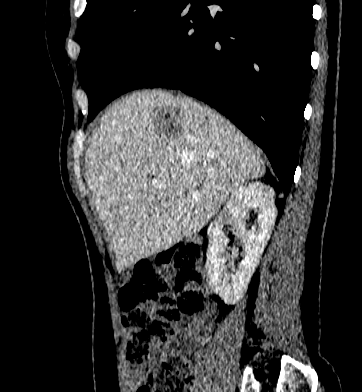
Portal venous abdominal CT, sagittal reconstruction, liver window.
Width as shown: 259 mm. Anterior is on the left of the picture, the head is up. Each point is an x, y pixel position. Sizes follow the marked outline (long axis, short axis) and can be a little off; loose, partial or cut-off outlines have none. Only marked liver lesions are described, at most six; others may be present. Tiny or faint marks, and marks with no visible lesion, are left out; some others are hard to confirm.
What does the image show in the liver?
A hypoattenuating focal lesion is seen in the liver; it measures about 27 by 23 mm on this plane.
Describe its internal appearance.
It measures about 70 HU against about 100 HU in the liver around it.